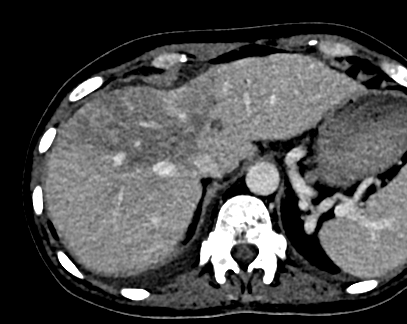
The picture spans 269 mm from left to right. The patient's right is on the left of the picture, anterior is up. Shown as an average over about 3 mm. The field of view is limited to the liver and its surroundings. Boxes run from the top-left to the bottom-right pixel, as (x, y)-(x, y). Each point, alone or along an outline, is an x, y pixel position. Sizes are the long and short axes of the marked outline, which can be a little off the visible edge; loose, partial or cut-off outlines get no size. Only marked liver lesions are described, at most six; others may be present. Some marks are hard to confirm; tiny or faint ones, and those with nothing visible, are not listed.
CT abdomen with intravenous contrast, portal venous phase, axial slice, liver window, W 200 L 90.
- Findings: This slice shows a large lobulated hypoattenuating lesion mostly in the right hepatic lobe.
- Appearance: Its attenuation is about 75 HU; the adjacent liver is about 95 HU. It may consist of adjoining lesions.
- Position: (134, 124).
- Impression: Large lobulated hypoattenuating lesion mostly in the right hepatic lobe.